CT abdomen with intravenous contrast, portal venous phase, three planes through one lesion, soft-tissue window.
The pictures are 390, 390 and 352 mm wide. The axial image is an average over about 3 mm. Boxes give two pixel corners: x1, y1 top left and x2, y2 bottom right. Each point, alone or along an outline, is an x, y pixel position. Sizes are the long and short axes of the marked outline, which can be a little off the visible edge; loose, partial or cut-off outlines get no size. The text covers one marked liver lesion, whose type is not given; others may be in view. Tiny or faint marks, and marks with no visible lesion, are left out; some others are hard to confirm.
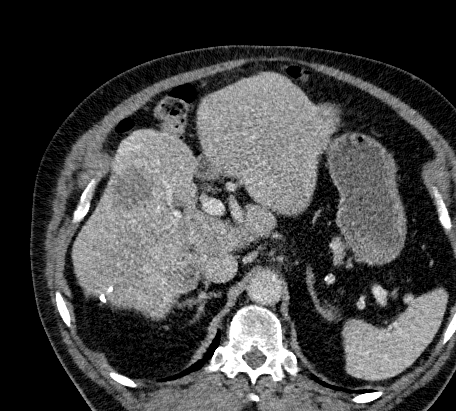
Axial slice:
This slice shows a hypoattenuating mass lesion mostly in the right hepatic lobe. It measures about 70 HU against about 90 HU in the liver around it. It enhances only in part, measuring from about 20 to 105 HU. Location on the image: (181, 271).
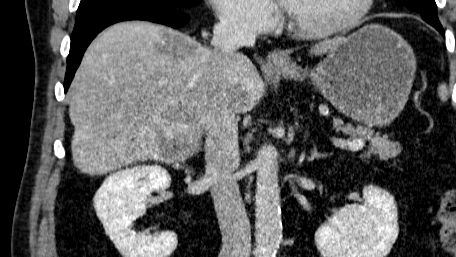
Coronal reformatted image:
Position: (180, 138).
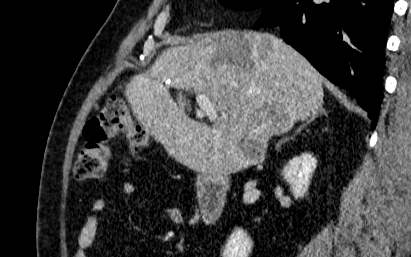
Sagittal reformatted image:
It lies at (271, 118).
Summary: Hypoattenuating mass lesion mostly in the right hepatic lobe.